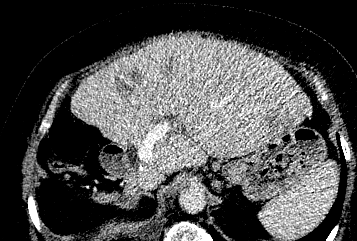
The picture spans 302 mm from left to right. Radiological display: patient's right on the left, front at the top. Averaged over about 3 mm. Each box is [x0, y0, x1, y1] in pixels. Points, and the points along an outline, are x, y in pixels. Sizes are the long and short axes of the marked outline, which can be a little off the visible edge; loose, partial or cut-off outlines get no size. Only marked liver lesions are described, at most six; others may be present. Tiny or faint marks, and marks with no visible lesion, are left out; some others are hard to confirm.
CT of the upper abdomen with intravenous contrast, portal venous phase, axial slice, narrow liver window (level 60, width 180 HU).
Three marked liver lesions are seen on this slice. (1) 2.6 x 2.1 cm hypoattenuating lesion in the liver, within [114, 68, 142, 96]. (2) Hypoattenuating lesion, in the liver, at (286, 125). It is larger on the slices above. (3) Hypoattenuating focal lesion, in the liver, at (169, 67). Lesion 1's attenuation is about 65 HU; the adjacent liver is about 90 HU.